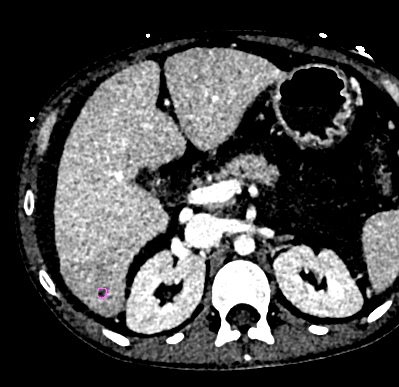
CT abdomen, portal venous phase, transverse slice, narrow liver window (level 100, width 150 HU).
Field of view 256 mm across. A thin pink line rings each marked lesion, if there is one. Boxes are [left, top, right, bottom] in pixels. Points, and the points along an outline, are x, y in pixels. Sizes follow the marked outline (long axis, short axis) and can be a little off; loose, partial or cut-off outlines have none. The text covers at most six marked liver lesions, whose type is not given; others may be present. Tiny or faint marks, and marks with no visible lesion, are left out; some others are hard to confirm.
This slice shows a hypoattenuating focal lesion in the right lobe, posteriorly, about 6 mm. It is too small to characterize.